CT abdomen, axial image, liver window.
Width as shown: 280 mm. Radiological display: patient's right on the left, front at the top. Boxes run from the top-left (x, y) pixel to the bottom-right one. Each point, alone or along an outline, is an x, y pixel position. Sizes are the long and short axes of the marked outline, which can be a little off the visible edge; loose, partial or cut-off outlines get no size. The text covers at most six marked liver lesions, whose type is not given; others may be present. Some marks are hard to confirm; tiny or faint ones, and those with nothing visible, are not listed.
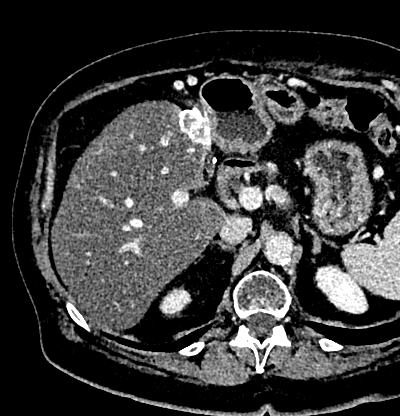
A hyperattenuating lesion is seen in the liver. Its attenuation is about 105 HU; the adjacent liver is about 40 HU. It contains markedly hyperattenuating material (over 500 HU) at (192, 112). Location on the image: (193, 123).